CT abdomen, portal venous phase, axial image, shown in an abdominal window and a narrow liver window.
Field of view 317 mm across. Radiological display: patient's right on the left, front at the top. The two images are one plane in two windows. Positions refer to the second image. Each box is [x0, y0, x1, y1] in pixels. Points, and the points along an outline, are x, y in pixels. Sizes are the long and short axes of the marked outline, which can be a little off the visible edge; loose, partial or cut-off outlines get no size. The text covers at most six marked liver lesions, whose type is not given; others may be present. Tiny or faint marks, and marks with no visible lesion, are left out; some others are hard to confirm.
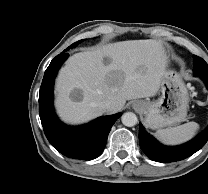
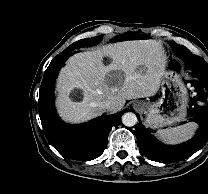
Four marked liver lesions are seen on this slice. (1) Rounded hypoattenuating mass lesion, 35 by 30 mm, in the left hepatic lobe, outline 110,70 121,70 124,72 125,74 125,79 124,80 123,84 119,88 117,87 109,87 104,82 104,78 105,77 105,75. (2) Round hypoattenuating lesion, 24 by 23 mm, mainly in the right lobe, outline 74,88 79,88 83,91 83,98 81,101 73,101 71,100 71,99 69,97 69,94 71,90 72,90. (3) 20 by 15 mm hypoattenuating lesion in the left hepatic lobe, outline 139,65 144,65 147,68 145,74 141,74 135,71 136,67. (4) Rounded hypoattenuating lesion, 16 by 15 mm, in the left liver lobe, outline 105,56 108,56 111,58 111,62 108,65 105,65 102,62 103,57. Lesion 1's attenuation is about 65 HU; the adjacent liver is about 95 HU.